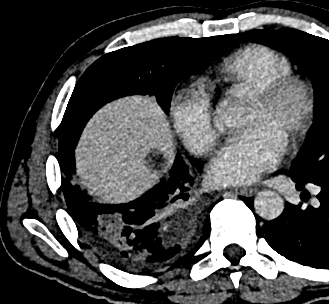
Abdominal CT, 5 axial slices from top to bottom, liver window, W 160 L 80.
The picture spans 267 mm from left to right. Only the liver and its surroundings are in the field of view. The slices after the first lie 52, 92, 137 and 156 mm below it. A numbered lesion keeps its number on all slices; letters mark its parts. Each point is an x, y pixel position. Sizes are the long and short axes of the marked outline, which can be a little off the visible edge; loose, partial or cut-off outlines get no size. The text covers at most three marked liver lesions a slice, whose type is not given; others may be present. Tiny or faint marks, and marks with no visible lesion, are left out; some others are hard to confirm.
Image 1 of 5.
(1) There is a hypoattenuating lesion in the right lobe, measuring about 1.8 x 1.7 cm. It is hypoattenuating to the liver parenchyma by about 55 HU (35 versus 90 HU).
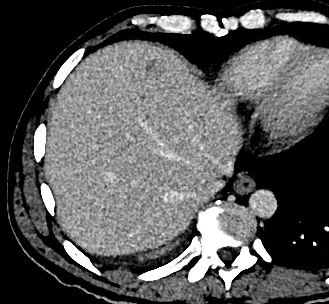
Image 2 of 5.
(2) A hypoattenuating lesion is seen in the liver. It is larger on the slices below. It measures about 65 HU against about 90 HU in the liver around it. It lies at (151, 67).
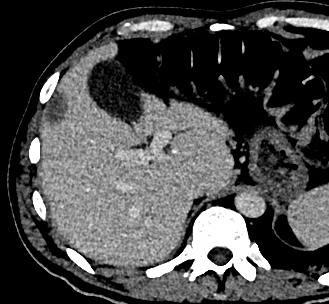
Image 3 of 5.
(3) There is an oval hypoattenuating lesion in the right lobe, measuring about 2.6 x 1.7 cm. It measures about 45 HU against about 90 HU in the liver around it.
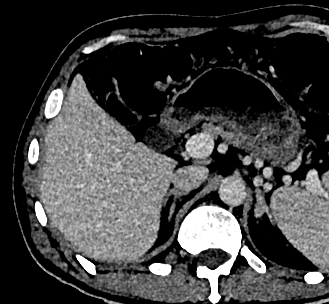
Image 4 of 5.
No marked lesion here.
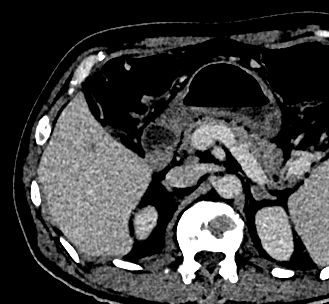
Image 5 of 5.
(4) A hypoattenuating focal lesion is seen in the right liver lobe. This slice passes near its upper end. Location on the image: (91, 146).
IMPRESSION: The scan holds four marked liver lesions. The largest is 2.1 x 2.5 x 2.9 cm in extent (transverse x anteroposterior x craniocaudal), about 7 mL.